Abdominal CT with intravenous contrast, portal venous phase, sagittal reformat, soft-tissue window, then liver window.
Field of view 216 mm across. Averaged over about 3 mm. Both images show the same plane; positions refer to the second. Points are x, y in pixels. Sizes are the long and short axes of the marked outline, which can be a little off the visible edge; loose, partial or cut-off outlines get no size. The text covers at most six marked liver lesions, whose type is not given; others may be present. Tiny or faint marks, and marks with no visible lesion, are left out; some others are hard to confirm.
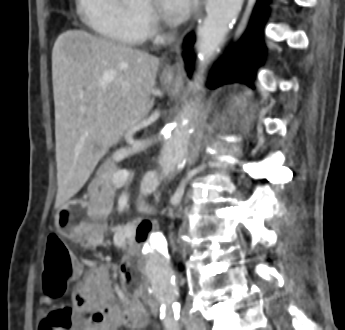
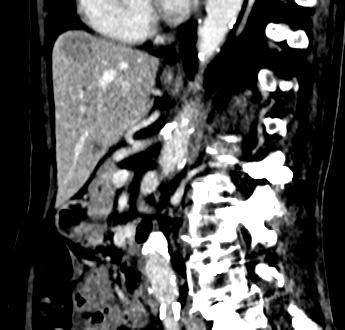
- Findings: This plane shows two marked liver lesions. (1) 21 by 18 mm rounded mildly hypoattenuating lesion in the left hepatic lobe, abutting the liver capsule, at (78, 47). (2) Hypoattenuating lesion in the left lobe, at (96, 146). Only its margin lies in this plane.
- Appearance: Lesion 1 is hypoattenuating to the liver parenchyma by about 15 HU (90 versus 105 HU).
- Impression: Two liver lesions in the left lobe, the largest 2.1 cm on this plane.